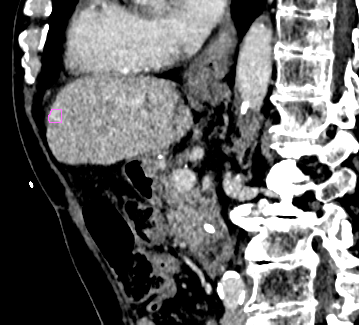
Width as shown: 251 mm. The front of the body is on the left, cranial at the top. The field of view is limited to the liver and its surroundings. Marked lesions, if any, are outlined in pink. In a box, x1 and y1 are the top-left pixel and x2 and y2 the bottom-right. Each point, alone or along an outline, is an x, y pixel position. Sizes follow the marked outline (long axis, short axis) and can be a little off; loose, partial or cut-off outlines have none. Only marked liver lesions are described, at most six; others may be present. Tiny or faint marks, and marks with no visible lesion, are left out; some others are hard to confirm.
CT of the upper abdomen, portal venous phase, sagittal reformatted image, liver window, W 200 L 70.
FINDINGS: This plane shows a round hyperattenuating focal lesion in the left lobe, about 10 x 9 mm. It is hyperattenuating to the liver parenchyma by about 30 HU (125 versus 95 HU).
Impression: Round hyperattenuating focal lesion in the left lobe, up to 1.0 cm here.